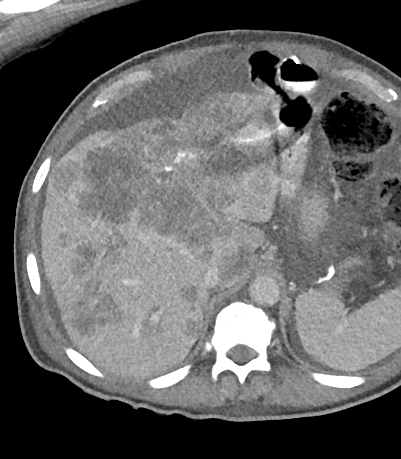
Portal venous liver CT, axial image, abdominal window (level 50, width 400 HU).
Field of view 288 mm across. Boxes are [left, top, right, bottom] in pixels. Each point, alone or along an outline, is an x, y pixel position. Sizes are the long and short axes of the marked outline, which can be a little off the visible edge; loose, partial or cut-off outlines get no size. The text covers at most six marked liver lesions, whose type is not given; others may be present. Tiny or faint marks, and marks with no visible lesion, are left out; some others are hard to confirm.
FINDINGS: This slice shows seven marked areas, which belong to six liver lesions. (1a) Large hypoattenuating part in the liver, at (117, 182). (2) Large hypoattenuating lesion in the right liver lobe, at (96, 308). (1b) 2.9 x 2.2 cm hypoattenuating part in the liver, within [219, 246, 252, 279]. (3) 1.3 x 1.2 cm hypoattenuating focal lesion in the liver, within [186, 321, 203, 336]. (4) Round hypoattenuating lesion, 1.3 x 1.1 cm, in the liver, within [181, 286, 197, 302]. (5) Hypoattenuating lesion in the right liver lobe, toward the back, at (148, 329). This slice passes near its lower end. Part 1a is hypoattenuating to the liver parenchyma by about 40 HU (65 versus 105 HU). It enhances only in part, measuring from about 30 to 95 HU. Its outline is notched, as when neighboring lesions touch.
Summary: Multiple liver lesions in both lobes. All are hypoattenuating to the liver.